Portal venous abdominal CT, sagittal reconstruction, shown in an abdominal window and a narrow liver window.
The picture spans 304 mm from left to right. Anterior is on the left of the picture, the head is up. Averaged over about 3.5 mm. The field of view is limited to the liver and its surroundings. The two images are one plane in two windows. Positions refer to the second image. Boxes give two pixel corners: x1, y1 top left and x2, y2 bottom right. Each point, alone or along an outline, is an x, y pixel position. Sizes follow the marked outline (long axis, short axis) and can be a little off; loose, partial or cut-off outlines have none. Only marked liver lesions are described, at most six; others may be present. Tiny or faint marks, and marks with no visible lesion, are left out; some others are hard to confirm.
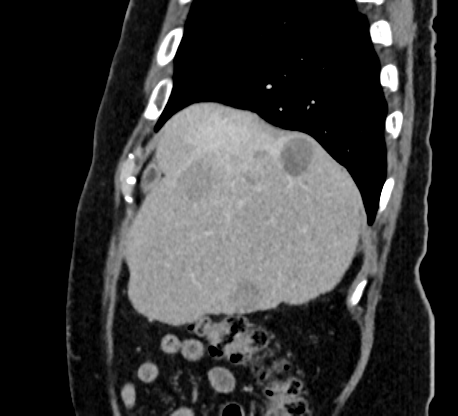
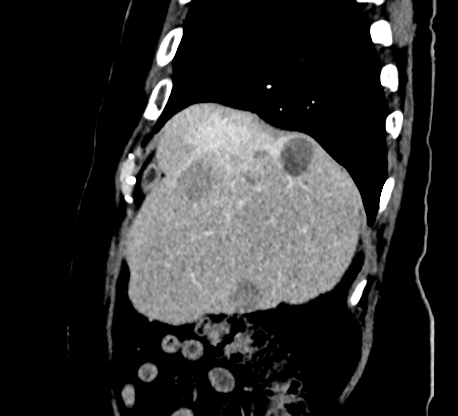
Findings: At least four marked liver lesions are seen on this plane. (1) 28 x 23 mm hypoattenuating lesion in the right liver lobe, outline 196,160 207,161 212,167 214,178 210,190 206,195 197,199 189,199 180,192 178,187 178,178 181,173. (2) Hypoattenuating, poorly enhancing lesion, 27 x 21 mm, in the right liver lobe, posteriorly, outline 295,137 303,137 304,139 309,140 313,146 313,153 305,171 298,175 291,175 284,169 281,159 281,152 286,143. (3) 20 x 20 mm rounded hypoattenuating lesion in the right liver lobe, outline 244,279 254,283 260,291 258,302 252,308 248,309 238,308 231,300 238,283. (4) Hypoattenuating focal lesion in the right liver lobe, at (252, 179). Only its margin lies in this plane. Lesion 1 is hypoattenuating to the liver parenchyma by about 25 HU (80 versus 105 HU).
Conclusion: Multiple liver lesions in the right lobe, up to 2.8 cm here. All are hypoattenuating to the liver.